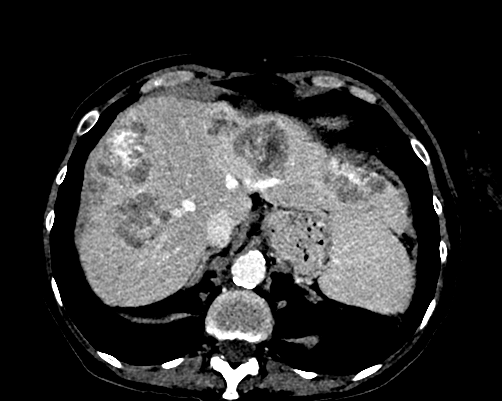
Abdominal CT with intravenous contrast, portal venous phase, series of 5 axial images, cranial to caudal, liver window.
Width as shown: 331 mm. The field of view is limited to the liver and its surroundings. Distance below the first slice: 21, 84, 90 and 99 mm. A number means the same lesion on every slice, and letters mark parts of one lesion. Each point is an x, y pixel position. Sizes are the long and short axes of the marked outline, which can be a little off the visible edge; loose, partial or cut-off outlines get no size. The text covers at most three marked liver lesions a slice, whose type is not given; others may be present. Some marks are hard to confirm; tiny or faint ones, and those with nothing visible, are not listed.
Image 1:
This slice shows four marked areas, which belong to three liver lesions. (1) Lobulated hypoattenuating lesion, 59 by 34 mm overall, in the left lobe, at (263, 142). (2a) Part with heterogeneous enhancement, 59 by 37 mm overall, in the liver, at (124, 156). (3) 41 by 33 mm mass lesion with heterogeneous contrast enhancement in the left lobe, at (352, 177). Lesion 1 is hypoattenuating to the liver parenchyma by about 40 HU (90 versus 130 HU). It enhances unevenly, from about 55 to 125 HU.
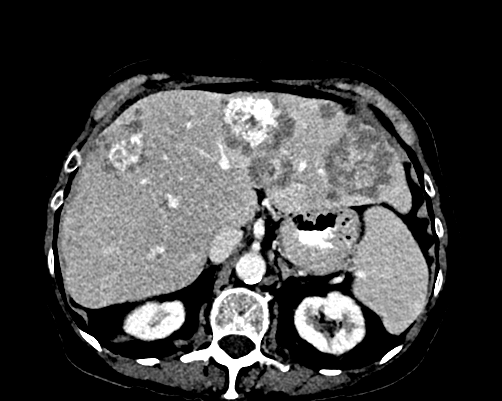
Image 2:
This slice shows at least four marked areas, which belong to at least three liver lesions. (1) 69 by 46 mm heterogeneously enhancing lesion in the left lobe, at (257, 125). (3a) 58 by 46 mm hypoattenuating part in the left liver lobe, at (359, 163). (2) Lesion with heterogeneous enhancement in the liver, at (121, 151).
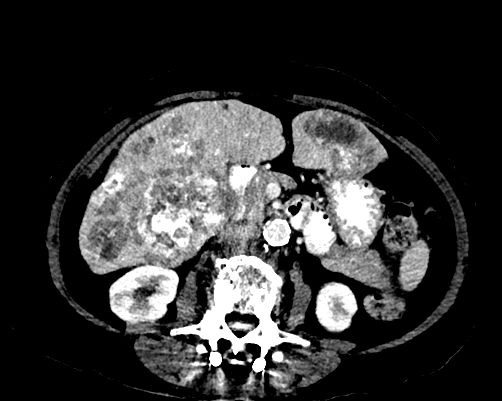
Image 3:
Three focal liver lesions are marked on this slice. (4) Lesion with heterogeneous enhancement mainly in the right lobe, 108 by 83 mm overall, at (172, 213). (5) 54 by 32 mm hypoattenuating mass in the left lobe, at (353, 151). (6) Hypoattenuating lesion, 4 mm, in the left hepatic lobe, at (225, 106). At this size, lesion 6 is too small to characterize. Lesion 4 may consist of adjoining lesions.
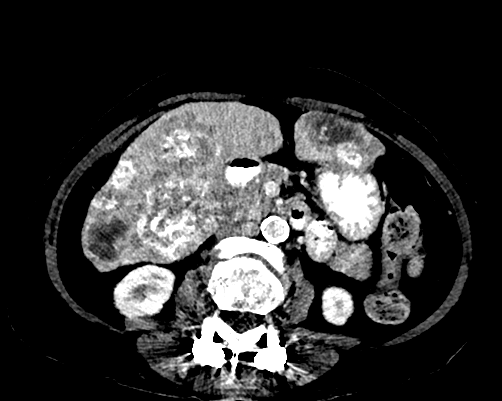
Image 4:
Two marked liver lesions are seen on this slice. (4) Large mass lesion with heterogeneous contrast enhancement mainly in the right lobe, subcapsular, at (162, 197). (5) 52 by 29 mm lesion with heterogeneous contrast enhancement in the left liver lobe, at (351, 147). Lesion 4's values run from about 55 to 200 HU.
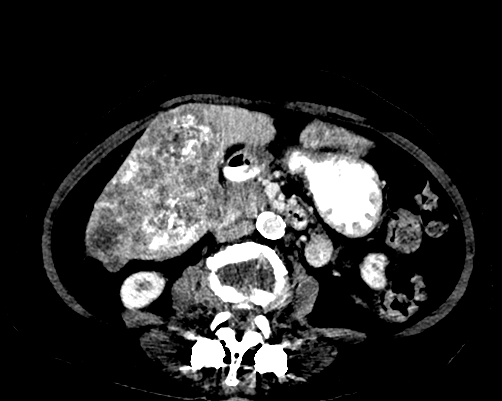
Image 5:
This slice shows at least two marked liver lesions. (4) Large lesion with heterogeneous contrast enhancement, mainly in the right lobe, subcapsular, at (166, 196). (5) Hypoattenuating focal lesion, in the left hepatic lobe, at (357, 147). This slice passes near its lower end. Lesion 4's values run from about 70 to 190 HU.
Summary: These slices show six marked liver lesions in both lobes.